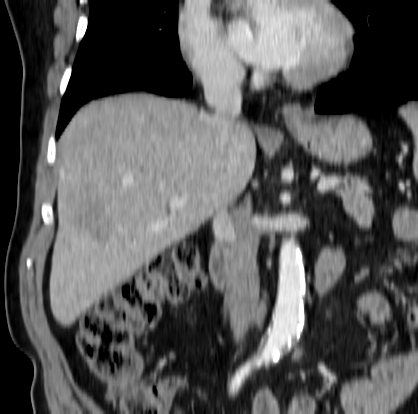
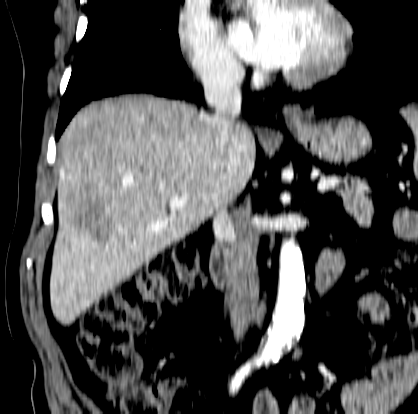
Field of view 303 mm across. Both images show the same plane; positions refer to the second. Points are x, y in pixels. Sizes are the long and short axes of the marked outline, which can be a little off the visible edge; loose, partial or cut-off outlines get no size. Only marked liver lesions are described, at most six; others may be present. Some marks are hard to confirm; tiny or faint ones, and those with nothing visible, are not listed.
CT abdomen, coronal reconstruction, shown in an abdominal window and a narrow liver window.
{"findings": "A hypoattenuating mass lesion is seen in the right hepatic lobe; it measures about 43 by 30 mm on this plane.", "appearance": "It is hypoattenuating to the liver parenchyma by about 20 HU (75 versus 95 HU).", "impression": "Hypoattenuating mass lesion in the right hepatic lobe, up to 4.3 cm here."}